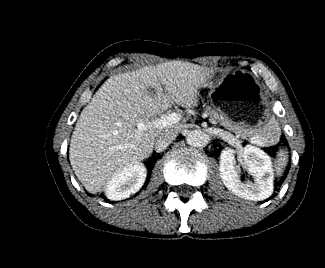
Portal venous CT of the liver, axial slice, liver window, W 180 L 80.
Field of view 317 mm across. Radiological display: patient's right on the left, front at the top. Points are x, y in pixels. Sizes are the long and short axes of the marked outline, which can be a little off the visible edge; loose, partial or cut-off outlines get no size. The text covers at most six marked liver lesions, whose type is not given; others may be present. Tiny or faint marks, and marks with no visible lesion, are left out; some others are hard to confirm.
FINDINGS: Round hypoattenuating lesion in the liver, about 1.1 x 1.0 cm. It measures about 65 HU against about 105 HU in the liver around it. Location on the image: (151, 91).
Impression: Round hypoattenuating lesion, 1.1 cm, in the liver.